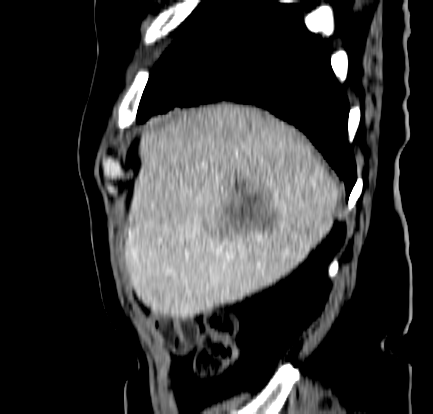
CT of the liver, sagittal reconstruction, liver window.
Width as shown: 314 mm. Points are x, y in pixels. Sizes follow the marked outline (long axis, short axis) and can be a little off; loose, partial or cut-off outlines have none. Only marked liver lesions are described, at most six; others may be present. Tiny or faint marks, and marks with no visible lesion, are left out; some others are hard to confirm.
Hypoattenuating mass in the right lobe, about 58 by 48 mm. It measures about 60 HU against about 90 HU in the liver around it.